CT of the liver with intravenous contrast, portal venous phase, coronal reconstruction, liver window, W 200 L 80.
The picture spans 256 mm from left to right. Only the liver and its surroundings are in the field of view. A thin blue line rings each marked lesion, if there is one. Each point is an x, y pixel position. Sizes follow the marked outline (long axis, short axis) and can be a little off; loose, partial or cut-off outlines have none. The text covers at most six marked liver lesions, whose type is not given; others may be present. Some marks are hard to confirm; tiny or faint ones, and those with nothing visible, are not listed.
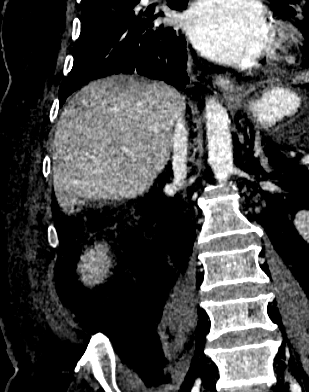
FINDINGS: No liver lesion is outlined on this plane.